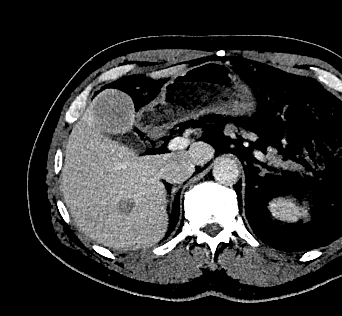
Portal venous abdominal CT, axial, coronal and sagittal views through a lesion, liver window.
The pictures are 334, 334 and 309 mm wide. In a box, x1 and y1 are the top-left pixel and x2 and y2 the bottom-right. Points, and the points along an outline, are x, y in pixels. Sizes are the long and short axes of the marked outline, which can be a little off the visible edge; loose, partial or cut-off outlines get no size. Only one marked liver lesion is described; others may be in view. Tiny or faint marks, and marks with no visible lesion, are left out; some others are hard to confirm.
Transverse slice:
Rounded mildly hypoattenuating mass mainly in the right lobe, subcapsular, about 4.2 x 3.8 cm. It measures about 65 HU against about 75 HU in the liver around it. Outline: 109,93 125,94 131,101 132,104 131,119 128,125 121,129 110,128 106,126 99,125 92,117 92,104 93,102 101,95 105,95.
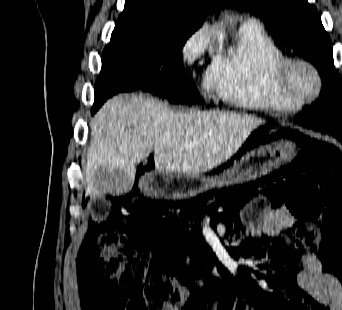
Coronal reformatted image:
4.2 x 3.0 cm. Its edge follows 99,166 110,166 111,169 124,169 124,171 127,172 128,175 131,175 132,178 131,189 127,190 126,196 106,196 106,190 105,189 94,189 94,184 92,183 93,169 98,169.
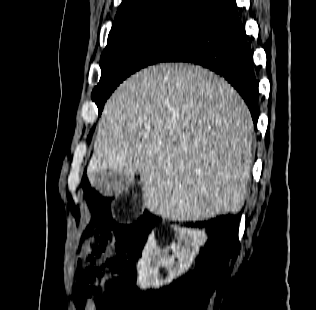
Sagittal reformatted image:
3.9 x 3.1 cm. Outline: 97,169 129,169 130,174 128,178 127,189 121,189 119,196 101,196 101,190 100,189 94,189 94,175 95,172 97,171.
Summary: The lesion spans 40 mm transverse, 37 mm anteroposterior and 30 mm craniocaudal, volume about 23 mL.